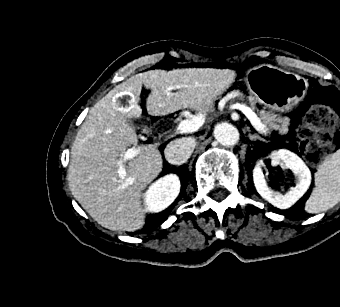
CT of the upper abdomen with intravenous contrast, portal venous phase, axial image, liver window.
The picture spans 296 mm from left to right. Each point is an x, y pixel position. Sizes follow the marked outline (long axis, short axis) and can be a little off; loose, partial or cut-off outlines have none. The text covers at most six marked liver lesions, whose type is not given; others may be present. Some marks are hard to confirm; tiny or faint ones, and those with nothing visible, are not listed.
- Findings: This slice shows a hypoattenuating lesion in the right lobe, toward the front.
- Appearance: Its attenuation is about 65 HU; the adjacent liver is about 120 HU. It is well defined.
- Position: It lies at (124, 101).
- Impression: Hypoattenuating lesion in the right lobe.